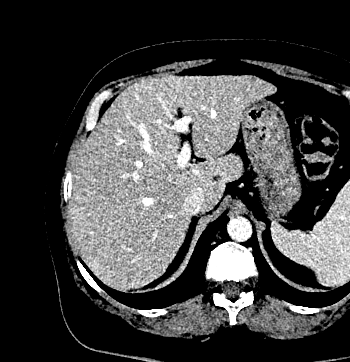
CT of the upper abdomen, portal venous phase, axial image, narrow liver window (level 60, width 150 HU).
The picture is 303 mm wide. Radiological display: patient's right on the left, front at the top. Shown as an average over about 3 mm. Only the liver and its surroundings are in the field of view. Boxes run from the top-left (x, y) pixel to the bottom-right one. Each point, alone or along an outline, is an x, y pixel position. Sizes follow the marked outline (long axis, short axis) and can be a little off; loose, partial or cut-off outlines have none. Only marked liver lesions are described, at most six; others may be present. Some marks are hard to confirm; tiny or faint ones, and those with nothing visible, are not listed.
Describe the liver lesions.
A hypoattenuating lesion is seen in the left liver lobe; it measures about 7 x 5 mm on this slice. It is too small to characterize.
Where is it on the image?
Its edge follows 217,175 220,178 218,180 213,180 212,178.